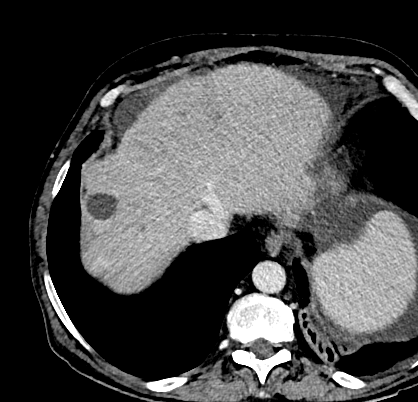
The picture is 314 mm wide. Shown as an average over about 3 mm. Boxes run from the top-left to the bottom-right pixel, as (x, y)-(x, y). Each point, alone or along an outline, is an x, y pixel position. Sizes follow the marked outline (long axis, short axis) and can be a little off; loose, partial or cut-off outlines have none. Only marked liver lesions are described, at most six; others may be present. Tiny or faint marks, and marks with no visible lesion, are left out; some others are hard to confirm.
CT abdomen, axial image, narrow liver window (level 40, width 200 HU).
This slice shows a hypoattenuating lesion in the right hepatic lobe. It is larger on the slices below. It measures about 5 HU against about 65 HU in the liver around it. It is well circumscribed. Location on the image: (100, 206).